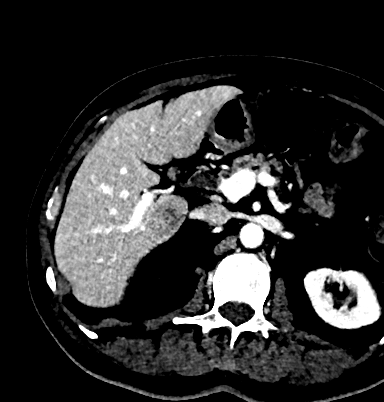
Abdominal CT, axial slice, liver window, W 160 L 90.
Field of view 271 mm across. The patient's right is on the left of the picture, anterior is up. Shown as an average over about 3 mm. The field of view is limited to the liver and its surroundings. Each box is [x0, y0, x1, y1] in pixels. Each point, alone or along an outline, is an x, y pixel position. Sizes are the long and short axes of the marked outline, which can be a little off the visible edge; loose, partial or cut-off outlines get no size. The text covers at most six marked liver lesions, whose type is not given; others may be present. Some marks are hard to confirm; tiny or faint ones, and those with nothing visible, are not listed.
- Findings: There is a hypoattenuating lesion mostly in the right hepatic lobe, measuring about 2.6 x 2.1 cm.
- Appearance: It is hypoattenuating to the liver parenchyma by about 30 HU (90 versus 120 HU). It is heterogeneous, ranging from about 55 to 115 HU.
- Position: Its edge follows 166,200 174,200 179,202 183,207 184,215 177,227 163,233 153,227 150,218 151,214 157,206.
- Impression: Hypoattenuating lesion mostly in the right hepatic lobe, up to 2.6 cm here.